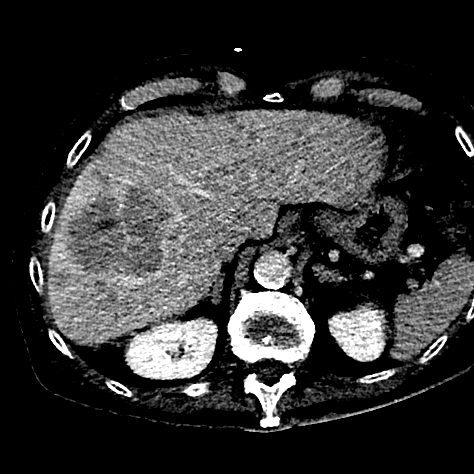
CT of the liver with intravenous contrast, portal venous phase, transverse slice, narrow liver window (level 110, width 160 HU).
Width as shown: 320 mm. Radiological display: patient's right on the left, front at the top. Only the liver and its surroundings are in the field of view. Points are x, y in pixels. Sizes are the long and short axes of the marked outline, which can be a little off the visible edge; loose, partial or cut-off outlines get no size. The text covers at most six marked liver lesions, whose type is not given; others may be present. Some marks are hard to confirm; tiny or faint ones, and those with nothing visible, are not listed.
Hypoattenuating lesion in the right liver lobe, about 7.2 x 5.8 cm. It is hypoattenuating to the liver parenchyma by about 30 HU (95 versus 125 HU).